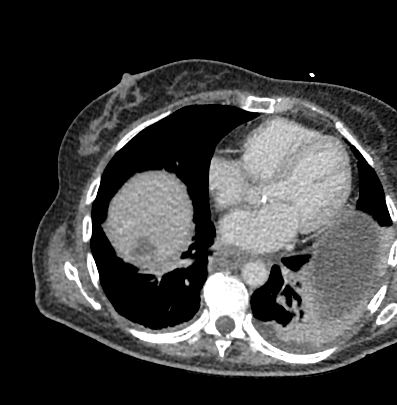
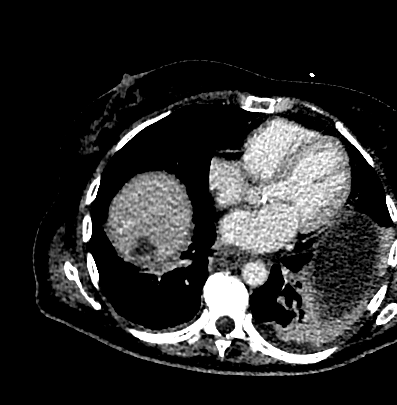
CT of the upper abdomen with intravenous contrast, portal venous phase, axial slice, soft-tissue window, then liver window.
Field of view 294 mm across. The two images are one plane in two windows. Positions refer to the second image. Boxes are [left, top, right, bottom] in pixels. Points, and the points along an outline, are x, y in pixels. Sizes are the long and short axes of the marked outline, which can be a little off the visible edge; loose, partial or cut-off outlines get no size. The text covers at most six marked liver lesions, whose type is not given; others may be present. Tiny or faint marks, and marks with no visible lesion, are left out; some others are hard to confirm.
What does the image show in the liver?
A round hypoattenuating focal lesion is seen in the right lobe; it measures about 20 by 17 mm on this slice.
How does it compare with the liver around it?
It measures about 30 HU against about 85 HU in the liver around it.
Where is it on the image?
Location on the image: [130, 237, 156, 259].